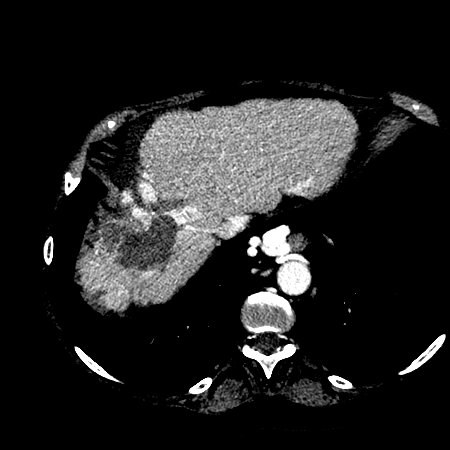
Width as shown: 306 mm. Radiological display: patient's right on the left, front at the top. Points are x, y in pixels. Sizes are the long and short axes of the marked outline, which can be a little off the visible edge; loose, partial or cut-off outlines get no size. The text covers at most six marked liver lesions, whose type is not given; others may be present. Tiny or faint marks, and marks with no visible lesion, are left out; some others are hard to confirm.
Abdominal CT with intravenous contrast, portal venous phase, axial slice, liver window.
Description: This slice shows a poorly enhancing, hypoattenuating mass in the right hepatic lobe. Its attenuation is about 60 HU; the adjacent liver is about 115 HU. Location on the image: (147, 247).
Conclusion: Poorly enhancing, hypoattenuating mass in the right hepatic lobe.